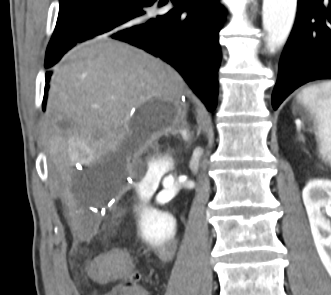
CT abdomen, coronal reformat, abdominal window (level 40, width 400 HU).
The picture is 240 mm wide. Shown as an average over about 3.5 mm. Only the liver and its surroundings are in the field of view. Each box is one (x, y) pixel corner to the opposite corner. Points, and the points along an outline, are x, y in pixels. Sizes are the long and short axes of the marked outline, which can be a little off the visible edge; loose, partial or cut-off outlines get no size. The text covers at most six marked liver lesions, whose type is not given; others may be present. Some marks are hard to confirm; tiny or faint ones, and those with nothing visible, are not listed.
There is a hyperattenuating lesion in the right hepatic lobe. It measures about 105 HU against about 75 HU in the liver around it. It lies at (83, 154).